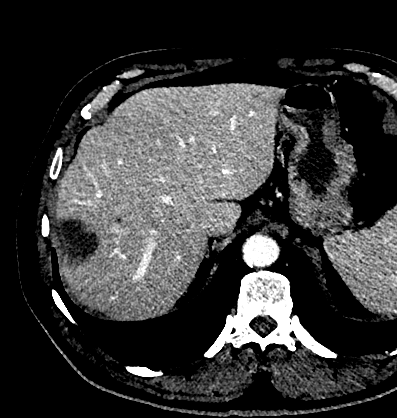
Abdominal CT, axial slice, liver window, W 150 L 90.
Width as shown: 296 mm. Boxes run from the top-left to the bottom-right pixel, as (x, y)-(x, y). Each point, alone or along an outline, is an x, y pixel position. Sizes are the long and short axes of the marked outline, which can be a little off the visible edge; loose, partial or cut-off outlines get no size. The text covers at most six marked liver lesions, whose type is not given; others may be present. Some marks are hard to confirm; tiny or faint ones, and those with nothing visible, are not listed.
This slice shows a hypoattenuating mass lesion in the right lobe. This slice passes near its upper end. Its attenuation is about 35 HU; the adjacent liver is about 90 HU. Location on the image: (76, 243).